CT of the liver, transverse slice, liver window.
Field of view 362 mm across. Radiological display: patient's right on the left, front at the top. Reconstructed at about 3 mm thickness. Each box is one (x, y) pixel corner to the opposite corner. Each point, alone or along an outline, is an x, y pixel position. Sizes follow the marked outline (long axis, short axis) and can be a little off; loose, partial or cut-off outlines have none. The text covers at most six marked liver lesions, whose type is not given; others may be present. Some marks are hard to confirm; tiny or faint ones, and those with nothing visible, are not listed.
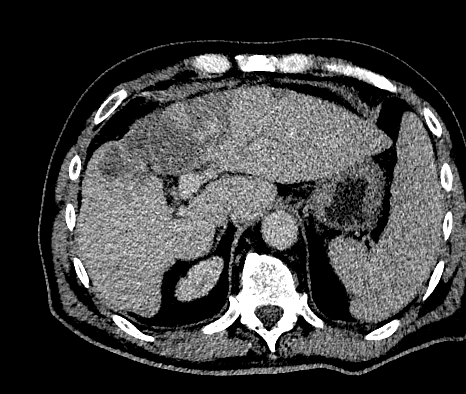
Description: Two focal liver lesions are marked on this slice. (1) Large lobulated slightly hypoattenuating lesion in the liver, at (170, 148). (2) 1.0 x 0.8 cm rounded hypoattenuating lesion in the left liver lobe, subcapsular, outline 275,90 280,90 283,92 281,98 276,99 272,96 272,92. Lesion 1 is hypoattenuating to the liver parenchyma by about 15 HU (50 versus 65 HU). It could be a cluster of lesions or two adjacent lesions that have merged.
Summary: Two liver lesions in both lobes on this slice.